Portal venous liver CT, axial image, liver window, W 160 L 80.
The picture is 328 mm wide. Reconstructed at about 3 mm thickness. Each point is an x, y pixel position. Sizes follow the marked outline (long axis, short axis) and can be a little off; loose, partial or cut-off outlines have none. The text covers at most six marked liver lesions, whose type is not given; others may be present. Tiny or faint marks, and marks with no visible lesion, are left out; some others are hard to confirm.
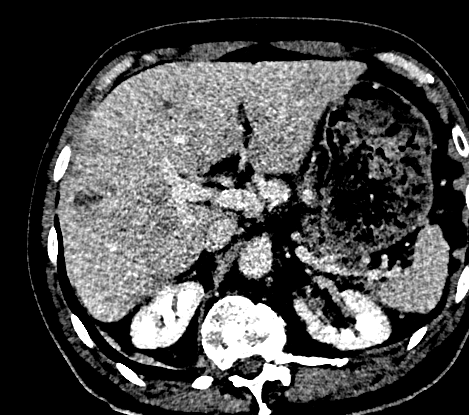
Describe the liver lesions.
This slice shows at least four marked liver lesions. (1) Large lobulated slightly hypoattenuating mass lesion mainly in the right lobe, at (141, 225). (2) Hypoattenuating lesion, in the left hepatic lobe, at (167, 108). (3) Mildly hypoattenuating focal lesion in the right liver lobe, at (92, 148). (4) Faintly hypoattenuating lesion in the left lobe, at (299, 85).
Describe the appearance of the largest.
Lesion 1 measures about 85 HU against about 100 HU in the liver around it. It enhances unevenly, from about 50 to 115 HU. It may consist of adjoining lesions.